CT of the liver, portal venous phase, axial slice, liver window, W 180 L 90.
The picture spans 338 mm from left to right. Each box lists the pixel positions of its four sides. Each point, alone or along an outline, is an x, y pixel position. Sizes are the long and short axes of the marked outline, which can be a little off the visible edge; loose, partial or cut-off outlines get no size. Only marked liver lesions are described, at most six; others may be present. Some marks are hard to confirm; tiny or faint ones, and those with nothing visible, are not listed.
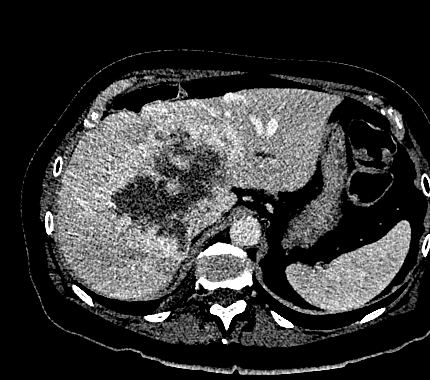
Large hypoattenuating lesion in the liver. It is hypoattenuating to the liver parenchyma by about 60 HU (55 versus 115 HU). It is partially enhancing, ranging from about 15 to 125 HU. Position: (158, 194).